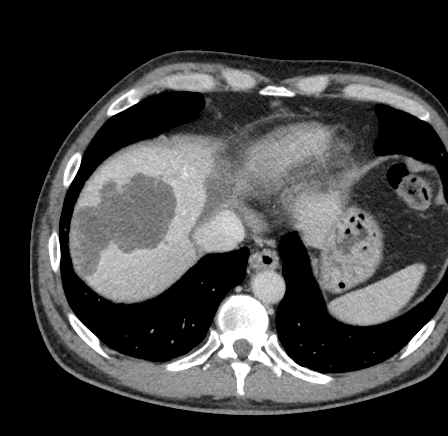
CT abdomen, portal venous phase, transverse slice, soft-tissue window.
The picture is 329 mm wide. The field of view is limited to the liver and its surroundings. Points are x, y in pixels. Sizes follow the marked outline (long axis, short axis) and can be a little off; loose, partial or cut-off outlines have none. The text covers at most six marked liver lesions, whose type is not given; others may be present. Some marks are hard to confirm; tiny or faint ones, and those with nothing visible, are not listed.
This slice shows a lobulated hypoattenuating mass lesion mainly in the right lobe, about 88 by 59 mm overall. It measures about 30 HU against about 130 HU in the liver around it. It could be a cluster of lesions or two adjacent lesions that have merged. It is well defined.